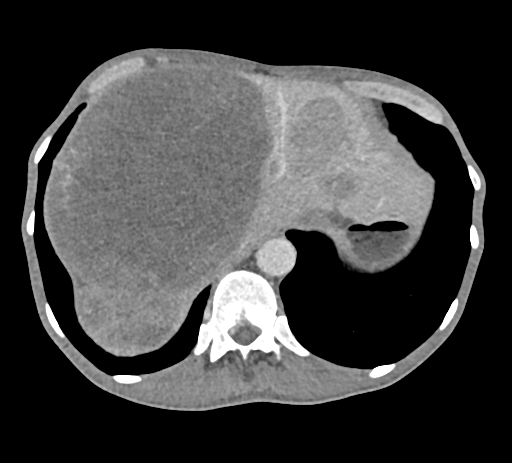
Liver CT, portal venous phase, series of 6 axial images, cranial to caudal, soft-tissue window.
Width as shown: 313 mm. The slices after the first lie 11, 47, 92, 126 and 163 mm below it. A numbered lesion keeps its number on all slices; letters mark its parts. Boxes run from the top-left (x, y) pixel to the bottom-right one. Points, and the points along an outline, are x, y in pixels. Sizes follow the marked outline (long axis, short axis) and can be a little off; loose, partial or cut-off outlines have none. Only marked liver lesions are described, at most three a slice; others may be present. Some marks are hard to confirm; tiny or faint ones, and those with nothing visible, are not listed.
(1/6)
There are at least three marked areas on this slice; they are parts of at least two liver lesions. (1a) 158 by 123 mm poorly enhancing, hypoattenuating part in the liver, subcapsular, within (48, 65) to (277, 293). (2) Lobulated hypoattenuating mass in the left lobe, 64 by 40 mm overall, within (287, 97) to (355, 199). (1b) Hypoattenuating part in the right lobe, toward the back, at (151, 330). Part 1a measures about 35 HU against about 95 HU in the liver around it.
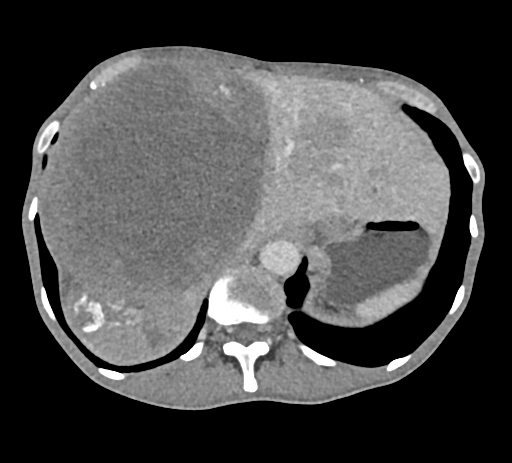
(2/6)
Two focal liver lesions are marked on this slice. (1) Hypoattenuating lesion, 187 by 124 mm, in the liver, within (50, 62) to (270, 352). (2) Lobulated hypoattenuating mass lesion in the left hepatic lobe, at (319, 137). Lesion 1 is hypoattenuating to the liver parenchyma by about 60 HU (40 versus 100 HU). Its attenuation is heterogeneous, from about 20 to 80 HU.
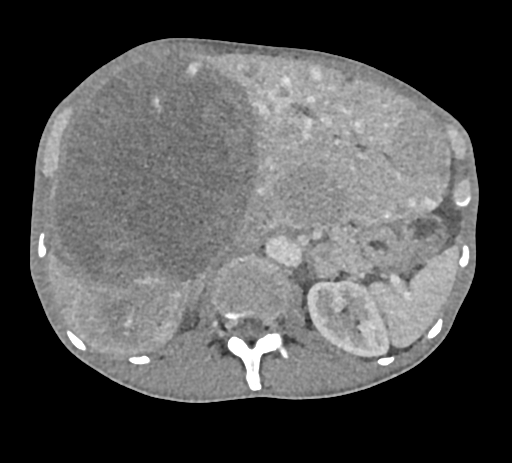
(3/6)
This slice shows three marked areas, which belong to two liver lesions. (1a) Large hypoattenuating part, in the liver, at (157, 175). (3) 39 by 35 mm rounded hypoattenuating lesion in the left liver lobe, within (390, 116) to (445, 176). (1b) Hypoattenuating part in the left hepatic lobe, at (289, 130). Part 1a measures about 45 HU against about 100 HU in the liver around it. It enhances only in part, measuring from about 20 to 85 HU.
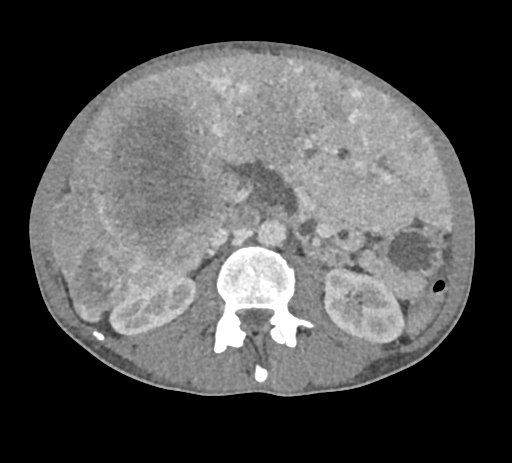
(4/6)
There are at least five marked areas on this slice; they are parts of at least four liver lesions. (1a) Large hypoattenuating part, mainly in the right lobe, at (157, 178). (1b) Large lobulated hypoattenuating part in the left hepatic lobe, at (275, 126). (4) Lesion, in the right hepatic lobe, at (101, 282). Part 1a measures about 55 HU against about 100 HU in the liver around it. It enhances only in part, measuring from about 30 to 85 HU.
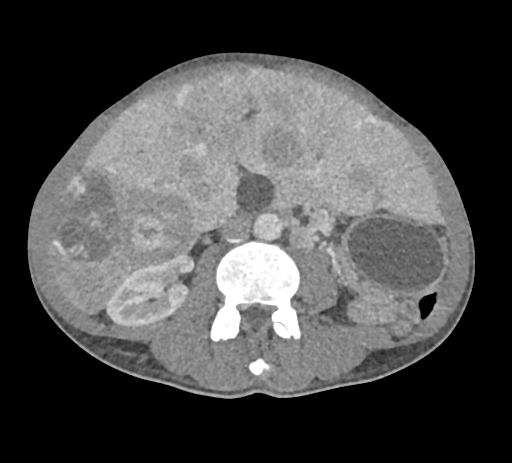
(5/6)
There are at least five marked areas on this slice; they are parts of at least four liver lesions. (5) Hypoattenuating lesion, 91 by 56 mm, in the right hepatic lobe, within (48, 171) to (195, 266). (6a) Hypoattenuating part in the liver, at (279, 147). It is larger on the slices below. (7) Faintly hypoattenuating focal lesion in the right liver lobe, at (93, 291). Lesion 5 is hypoattenuating to the liver parenchyma by about 35 HU (70 versus 105 HU). It enhances only in part, measuring from about 35 to 120 HU.
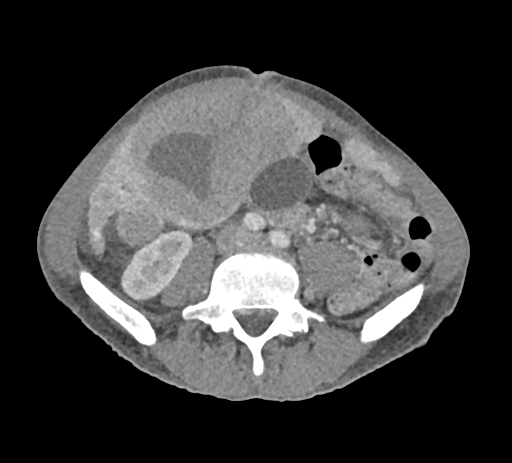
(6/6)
At least two marked liver lesions are seen on this slice. (6) Large hypoattenuating mass lesion in the liver, at (202, 153). (5) Hypoattenuating lesion, in the right hepatic lobe, at (138, 224). This slice passes near its lower end. Lesion 6 measures about 75 HU against about 100 HU in the liver around it. It is partially enhancing, ranging from about 25 to 95 HU.
Impression: The scan holds more than 15 marked liver lesions in both lobes.